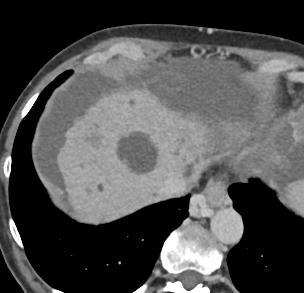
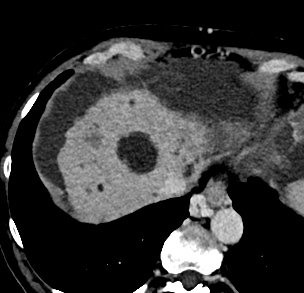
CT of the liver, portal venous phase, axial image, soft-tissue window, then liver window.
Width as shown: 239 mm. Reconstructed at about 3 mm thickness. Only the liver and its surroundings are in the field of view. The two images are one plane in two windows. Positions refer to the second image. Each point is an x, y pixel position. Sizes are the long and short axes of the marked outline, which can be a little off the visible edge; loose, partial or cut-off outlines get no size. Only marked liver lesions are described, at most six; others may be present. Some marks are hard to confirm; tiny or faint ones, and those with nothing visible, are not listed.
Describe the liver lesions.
This slice shows at least four marked liver lesions. (1) Hypoattenuating focal lesion, 3.4 x 2.7 cm, in the liver, at (136, 150). (2) Hypoattenuating lesion in the right hepatic lobe, at (93, 137). (3) 0.6 cm hypoattenuating lesion in the right lobe, at (100, 187). (4) Hypoattenuating lesion, 0.5 cm, in the liver, at (131, 102). Lesions 3 and 4 are too small to characterize.
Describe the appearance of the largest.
Lesion 1's attenuation is about 10 HU; the adjacent liver is about 95 HU. It is well defined.